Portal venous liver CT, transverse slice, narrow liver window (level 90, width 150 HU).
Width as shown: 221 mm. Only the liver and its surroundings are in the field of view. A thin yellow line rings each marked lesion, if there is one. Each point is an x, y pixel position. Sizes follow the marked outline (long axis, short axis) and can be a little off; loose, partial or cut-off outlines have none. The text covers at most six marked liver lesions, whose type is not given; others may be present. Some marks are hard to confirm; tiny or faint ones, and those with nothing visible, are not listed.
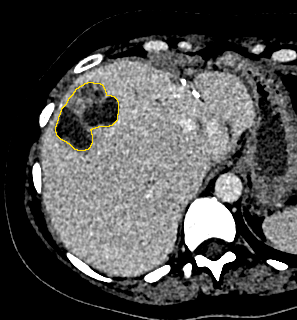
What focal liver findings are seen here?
Hypoattenuating lesion in the right hepatic lobe, about 51 by 38 mm.
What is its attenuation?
Its attenuation is about 35 HU; the adjacent liver is about 110 HU. It is partially enhancing, ranging from about 15 to 85 HU. Its margin is well defined.